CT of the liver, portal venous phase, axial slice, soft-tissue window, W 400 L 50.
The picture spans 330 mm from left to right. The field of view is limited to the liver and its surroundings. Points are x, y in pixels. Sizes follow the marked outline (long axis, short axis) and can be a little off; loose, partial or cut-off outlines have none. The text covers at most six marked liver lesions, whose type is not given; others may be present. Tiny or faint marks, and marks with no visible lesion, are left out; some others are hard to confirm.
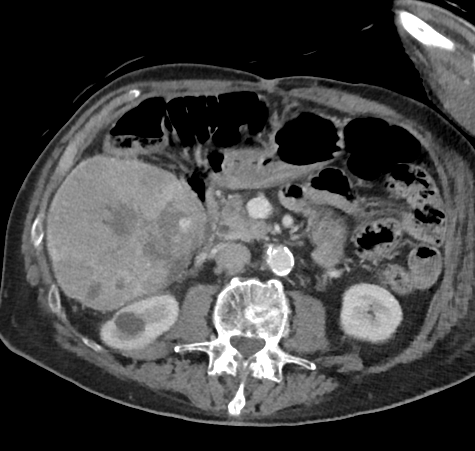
There is a rounded mass lesion mainly in the right lobe, abutting the liver capsule, measuring about 110 x 100 mm. It enhances unevenly, from about 45 to 100 HU.